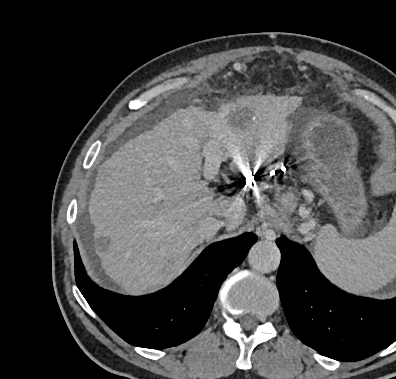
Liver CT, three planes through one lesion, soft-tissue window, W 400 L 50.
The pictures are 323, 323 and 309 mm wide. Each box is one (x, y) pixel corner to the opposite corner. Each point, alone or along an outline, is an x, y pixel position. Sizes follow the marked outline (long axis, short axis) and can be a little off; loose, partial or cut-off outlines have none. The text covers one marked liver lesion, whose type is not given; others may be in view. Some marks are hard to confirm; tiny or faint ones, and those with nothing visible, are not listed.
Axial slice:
Hypoattenuating lesion in the liver, about 14 by 13 mm. Its attenuation is about 40 HU; the adjacent liver is about 80 HU. Position: (95, 236) to (110, 252).
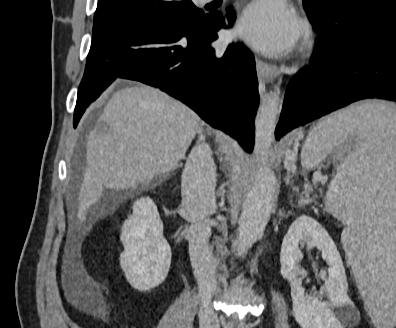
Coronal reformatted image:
14 by 13 mm. Position: (95, 120) to (110, 134).
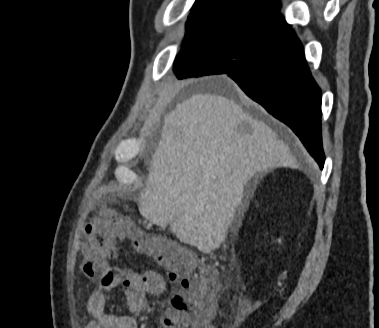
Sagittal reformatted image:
14 by 13 mm. Position: (236, 120) to (252, 134).
IMPRESSION: The lesion spans 13 mm transverse, 14 mm anteroposterior and 12 mm craniocaudal, volume about 1.3 mL.